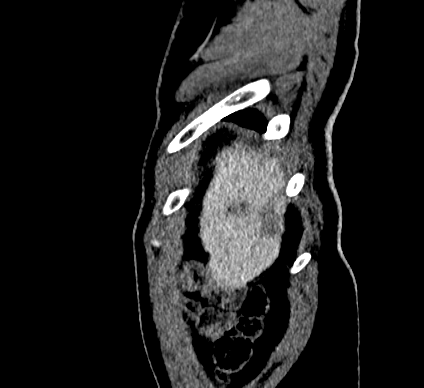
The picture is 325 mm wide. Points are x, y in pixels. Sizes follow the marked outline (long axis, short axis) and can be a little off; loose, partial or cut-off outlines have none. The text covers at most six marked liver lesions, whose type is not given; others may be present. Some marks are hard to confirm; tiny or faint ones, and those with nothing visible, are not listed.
Liver CT with intravenous contrast, portal venous phase, sagittal reformatted image, narrow liver window (level 70, width 160 HU).
Two marked liver lesions are seen on this plane. (1) Oval hypoattenuating lesion, in the right hepatic lobe, at (269, 214). Only its margin lies in this plane. (2) 16 by 10 mm ovoid hypoattenuating, poorly enhancing lesion in the right hepatic lobe, at (238, 207). Lesion 1's attenuation is about 60 HU; the adjacent liver is about 85 HU.